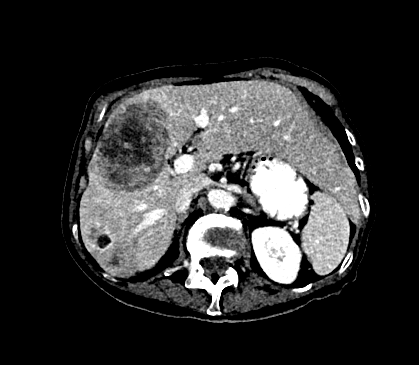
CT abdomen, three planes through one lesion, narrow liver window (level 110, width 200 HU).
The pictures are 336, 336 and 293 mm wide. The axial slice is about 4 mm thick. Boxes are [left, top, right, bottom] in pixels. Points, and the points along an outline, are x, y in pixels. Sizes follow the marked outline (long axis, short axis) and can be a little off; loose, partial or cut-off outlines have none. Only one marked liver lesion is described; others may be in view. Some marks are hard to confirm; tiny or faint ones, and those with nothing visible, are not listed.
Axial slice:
An oval hypoattenuating mass lesion is seen mainly in the right lobe; it measures about 79 x 56 mm on this slice. It is hypoattenuating to the liver parenchyma by about 65 HU (75 versus 140 HU). Its attenuation is heterogeneous, from about 30 to 110 HU. Its margin is well defined. Its outline runs through 147,101 153,101 157,103 166,113 164,127 168,135 168,145 164,153 163,167 152,183 146,187 130,191 109,188 106,186 102,176 96,168 100,139 110,120 120,113 126,106 134,103 144,103.
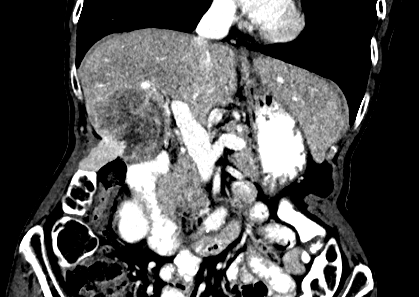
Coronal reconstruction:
63 x 50 mm. Its edge follows 134,88 140,88 148,92 158,102 162,110 164,120 165,136 160,151 154,158 141,162 133,161 124,155 122,146 113,136 99,128 99,123 95,114 96,107 106,103 113,94 126,89.
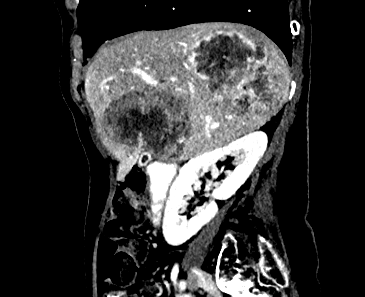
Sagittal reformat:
74 x 64 mm. Outline: 147,86 155,88 170,88 186,97 189,102 189,134 183,143 182,152 179,157 170,162 159,160 141,148 139,148 133,153 127,153 123,148 113,144 107,138 101,126 105,109 114,99 127,92 139,90.
IMPRESSION: The lesion has a longest axial diameter of 79 mm over all slices, spans 62 mm from top to bottom and holds about 120 mL.